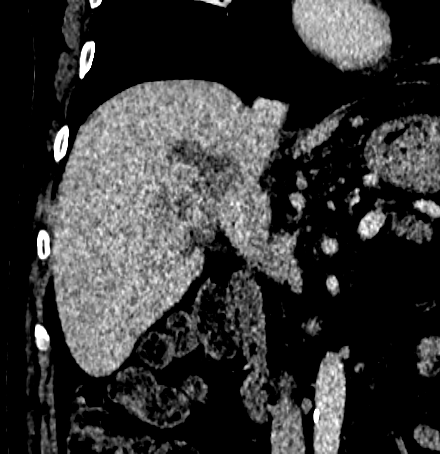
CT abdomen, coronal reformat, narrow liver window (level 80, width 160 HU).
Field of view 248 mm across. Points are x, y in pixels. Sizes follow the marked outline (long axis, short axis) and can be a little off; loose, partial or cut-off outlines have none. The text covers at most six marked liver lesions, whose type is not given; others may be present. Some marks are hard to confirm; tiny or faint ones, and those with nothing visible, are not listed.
{"findings": "There is a large hypoattenuating lesion mainly in the right lobe.", "appearance": "It measures about 65 HU against about 90 HU in the liver around it. Its attenuation is heterogeneous, from about 30 to 100 HU. It could be a cluster of lesions or two adjacent lesions that have merged.", "position": "(207, 178).", "impression": "Large hypoattenuating lesion mainly in the right lobe on this plane."}